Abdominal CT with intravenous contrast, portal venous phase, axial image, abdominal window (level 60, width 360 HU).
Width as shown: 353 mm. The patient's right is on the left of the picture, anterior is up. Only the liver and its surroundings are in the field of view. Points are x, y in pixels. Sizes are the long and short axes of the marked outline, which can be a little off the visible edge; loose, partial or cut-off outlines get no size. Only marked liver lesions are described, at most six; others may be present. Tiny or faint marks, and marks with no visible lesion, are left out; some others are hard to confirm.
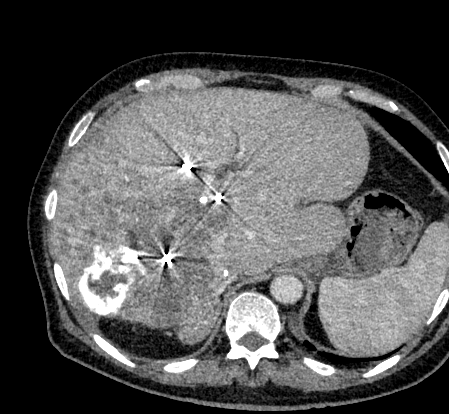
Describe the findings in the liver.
This slice shows a large lobulated heterogeneous mass mainly in the right lobe.
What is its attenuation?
It may consist of adjoining lesions. A markedly hyperattenuating focus of over 500 HU lies within it.
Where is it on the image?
Position: (123, 266).